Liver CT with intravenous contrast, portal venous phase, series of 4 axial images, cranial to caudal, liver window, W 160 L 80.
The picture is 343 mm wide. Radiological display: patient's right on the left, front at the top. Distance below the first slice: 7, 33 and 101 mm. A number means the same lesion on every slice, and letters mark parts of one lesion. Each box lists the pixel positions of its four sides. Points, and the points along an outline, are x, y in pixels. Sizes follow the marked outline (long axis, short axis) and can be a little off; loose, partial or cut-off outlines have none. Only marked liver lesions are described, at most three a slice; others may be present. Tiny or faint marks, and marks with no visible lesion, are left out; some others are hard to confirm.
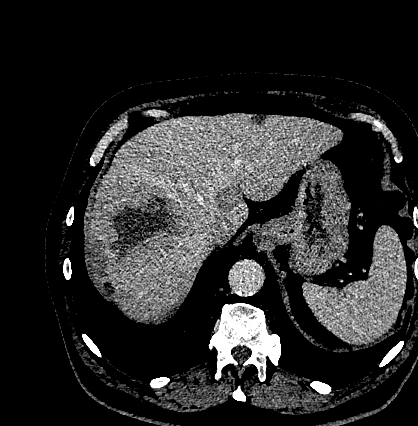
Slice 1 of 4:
This slice shows three marked liver lesions. (1) Large mass with heterogeneous contrast enhancement, mostly in the right hepatic lobe, at (140, 252). (2) Hypoattenuating lesion, 24 x 20 mm, in the left lobe, within left=214, top=187, right=240, bottom=212. (3) 12 x 9 mm oval hypoattenuating lesion in the left liver lobe, subcapsular, within left=251, top=114, right=265, bottom=124. Lesion 1 is partially enhancing, ranging from about 20 to 95 HU.
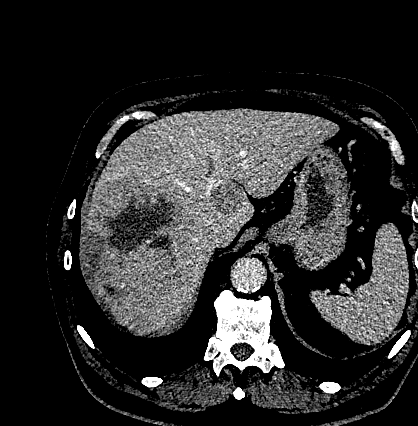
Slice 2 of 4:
This slice shows two marked liver lesions. (1) Large heterogeneously enhancing mass lesion mainly in the right lobe, at (142, 246). (2) Rounded hypoattenuating lesion, 27 x 26 mm, in the left hepatic lobe, within left=211, top=184, right=243, bottom=214. Lesion 1 enhances only in part, measuring from about 20 to 95 HU.
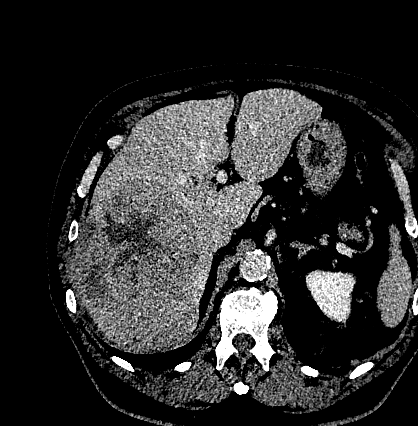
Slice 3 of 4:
(1) This slice shows a slightly hypoattenuating lesion mainly in the right lobe, about 128 x 103 mm. Its attenuation is about 65 HU; the adjacent liver is about 80 HU. Position: left=79, top=180, right=203, bottom=334.
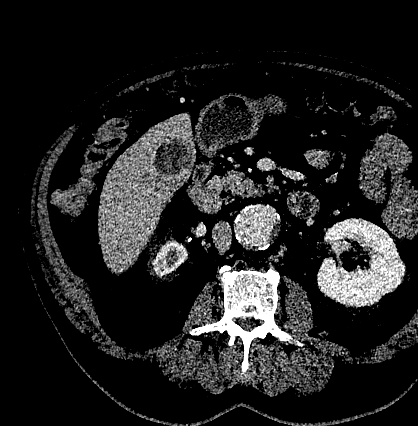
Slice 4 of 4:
(4) Round hypoattenuating, poorly enhancing mass lesion in the liver, about 33 x 29 mm. Its attenuation is about 35 HU; the adjacent liver is about 80 HU. Position: left=155, top=139, right=192, bottom=175.
Impression: Four marked liver lesions are seen on these slices in both lobes.